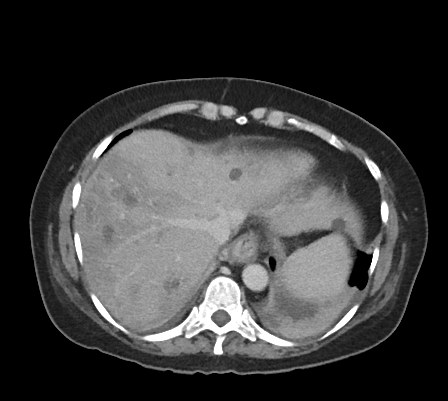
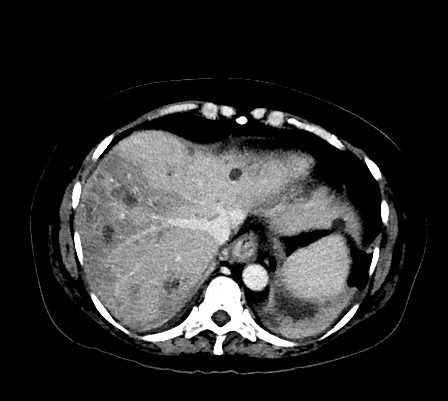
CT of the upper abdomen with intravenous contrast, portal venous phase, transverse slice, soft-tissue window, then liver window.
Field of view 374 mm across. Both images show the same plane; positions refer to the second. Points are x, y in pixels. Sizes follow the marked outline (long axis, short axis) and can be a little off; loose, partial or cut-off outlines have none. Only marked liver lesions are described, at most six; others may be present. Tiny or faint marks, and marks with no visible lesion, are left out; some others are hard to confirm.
On this image: This slice shows at least eight marked areas, which belong to at least four liver lesions. (1a) Large slightly hypoattenuating part mostly in the right hepatic lobe, at (115, 167). This slice passes near its upper end. (2) Slightly hypoattenuating lesion, in the left hepatic lobe, at (260, 167). It is larger on the slices below. (1b) Hypoattenuating part, in the right hepatic lobe, at (107, 233). This slice passes near its upper end. (3) 15 x 13 mm round poorly enhancing, hypoattenuating focal lesion in the liver, at (172, 284). (1c) Faintly hypoattenuating part in the right lobe, at (127, 230). It is larger on the slices below. (1d) Hypoattenuating part in the right lobe, toward the back, at (134, 290). It is larger on the slices below. Part 1a is hypoattenuating to the liver parenchyma by about 15 HU (50 versus 65 HU). Its outline is notched, as when neighboring lesions touch.
Summary: Multiple liver lesions in both lobes. All are hypoattenuating to the liver.